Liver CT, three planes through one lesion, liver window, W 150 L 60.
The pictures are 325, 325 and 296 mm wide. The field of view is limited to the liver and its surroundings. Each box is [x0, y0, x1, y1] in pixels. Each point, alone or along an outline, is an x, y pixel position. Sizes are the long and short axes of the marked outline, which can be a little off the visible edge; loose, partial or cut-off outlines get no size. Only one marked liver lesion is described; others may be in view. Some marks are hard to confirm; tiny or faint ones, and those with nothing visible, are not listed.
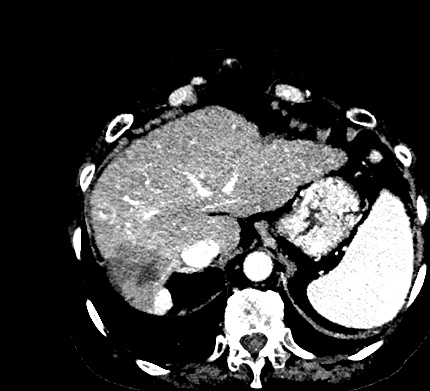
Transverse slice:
An oval hyperattenuating focal lesion is seen in the right liver lobe; it measures about 19 by 14 mm on this slice. It lies within [153, 290, 170, 311].
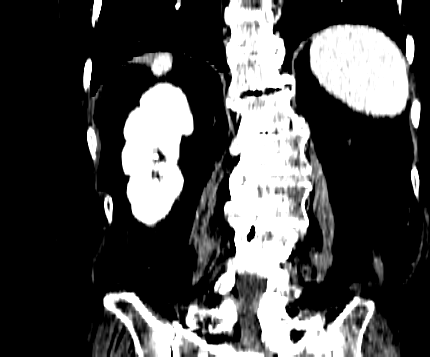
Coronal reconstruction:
19 by 13 mm. It lies within [152, 52, 171, 74].
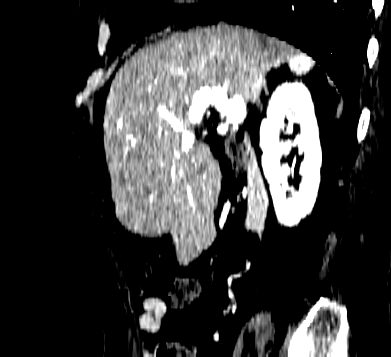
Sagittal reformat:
19 by 16 mm. Its bounding box is [290, 52, 311, 74].
Impression: Oval hyperattenuating focal lesion in the right liver lobe.